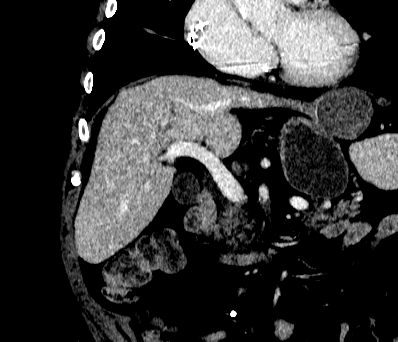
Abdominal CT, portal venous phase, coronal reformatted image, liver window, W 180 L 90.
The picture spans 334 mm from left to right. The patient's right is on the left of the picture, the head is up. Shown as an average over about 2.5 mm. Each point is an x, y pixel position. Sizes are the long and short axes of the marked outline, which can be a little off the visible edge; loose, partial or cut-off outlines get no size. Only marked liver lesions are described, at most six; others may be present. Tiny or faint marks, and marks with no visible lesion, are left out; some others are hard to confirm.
On this image: Hypoattenuating, poorly enhancing lesion in the left lobe, about 57 x 43 mm. Its attenuation is about 50 HU; the adjacent liver is about 105 HU.
Conclusion: Hypoattenuating, poorly enhancing lesion in the left lobe, up to 5.7 cm here.